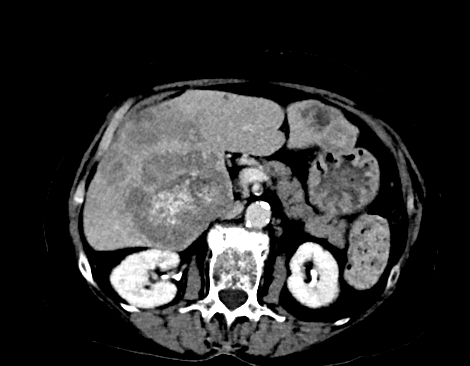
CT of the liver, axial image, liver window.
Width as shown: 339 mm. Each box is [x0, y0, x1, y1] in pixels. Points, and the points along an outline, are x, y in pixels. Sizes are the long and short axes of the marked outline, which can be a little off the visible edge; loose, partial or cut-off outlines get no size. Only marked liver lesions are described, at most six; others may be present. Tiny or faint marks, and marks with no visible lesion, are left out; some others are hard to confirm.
Description: This slice shows at least four marked areas, which belong to at least two liver lesions. (1a) Hypoattenuating part, 7.8 x 7.0 cm, in the liver, outline 192,148 204,156 214,155 217,158 229,185 230,205 225,211 208,220 183,245 162,246 140,232 124,210 125,190 128,185 139,180 143,162 150,154 184,153. (1b) 5.4 x 2.8 cm hypoattenuating part in the liver, outline 163,105 171,105 175,107 184,118 192,121 197,128 198,138 193,142 190,142 174,137 167,137 161,139 151,146 137,149 130,148 125,137 125,129 129,120 138,113. (2) Hypoattenuating focal lesion, 2.6 x 1.9 cm, in the left liver lobe, outline 310,103 317,104 335,114 334,121 322,131 315,131 308,126 301,117 301,108 304,105. (1c) Rounded slightly hypoattenuating part, 2.2 x 1.9 cm, in the right lobe, outline 109,155 115,156 122,160 126,170 126,178 124,181 116,184 108,184 101,176 101,163 103,159. Part 1a's attenuation is about 80 HU; the adjacent liver is about 100 HU. It is heterogeneous, ranging from about 65 to 120 HU.
IMPRESSION: Multiple liver lesions in both lobes, up to 7.8 cm here. All are hypoattenuating to the liver.